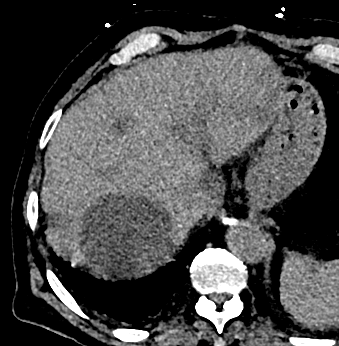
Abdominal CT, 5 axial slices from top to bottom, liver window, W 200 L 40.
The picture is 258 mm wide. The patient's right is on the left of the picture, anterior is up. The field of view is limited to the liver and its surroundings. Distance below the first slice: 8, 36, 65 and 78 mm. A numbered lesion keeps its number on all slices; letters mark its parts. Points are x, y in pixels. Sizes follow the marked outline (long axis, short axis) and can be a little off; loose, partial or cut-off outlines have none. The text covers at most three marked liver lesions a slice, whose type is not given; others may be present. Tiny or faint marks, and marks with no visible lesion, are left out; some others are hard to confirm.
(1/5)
At least four marked liver lesions are seen on this slice. (1) 73 x 68 mm lesion in the right liver lobe, subcapsular, at (121, 236). (2) Mass lesion in the left liver lobe, at (263, 114). It is larger on the slices above. (3) Lesion, 18 x 17 mm, in the liver, subcapsular, at (210, 181).
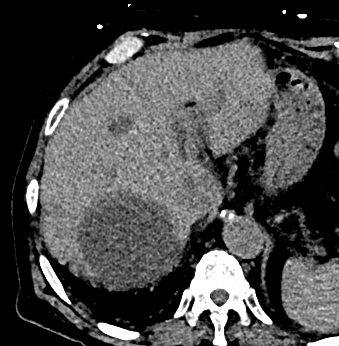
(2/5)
This slice shows at least two marked liver lesions. (1) Round lesion, 79 x 72 mm, in the right lobe, subcapsular, at (125, 240). (4) Oval lesion, 20 x 14 mm, in the liver, at (121, 125).
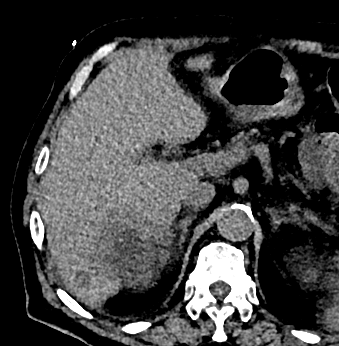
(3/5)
This slice shows two marked areas that join into one lesion outside it. (1a) Part, in the right lobe, posteriorly, at (123, 250). (1b) Rounded part, 12 x 10 mm, in the right hepatic lobe, toward the back, at (83, 278).
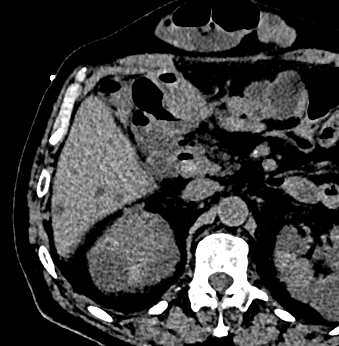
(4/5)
At least two marked liver lesions are seen on this slice. (5) Focal lesion, 9 mm, in the right liver lobe, at (59, 208). (6) Lesion, 8 x 6 mm, in the right liver lobe, at (100, 191). Both are too small to characterize.
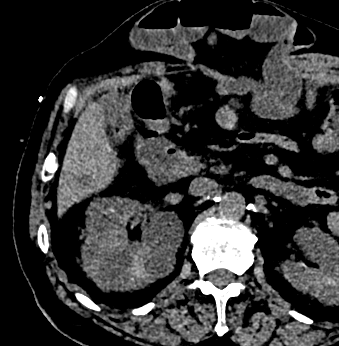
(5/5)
(7) There is a rounded focal lesion in the right lobe, measuring about 10 x 9 mm. Location on the image: (84, 180).
Summary: Seven marked liver lesions are seen on these slices in both lobes.